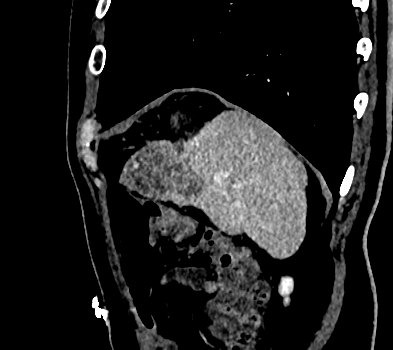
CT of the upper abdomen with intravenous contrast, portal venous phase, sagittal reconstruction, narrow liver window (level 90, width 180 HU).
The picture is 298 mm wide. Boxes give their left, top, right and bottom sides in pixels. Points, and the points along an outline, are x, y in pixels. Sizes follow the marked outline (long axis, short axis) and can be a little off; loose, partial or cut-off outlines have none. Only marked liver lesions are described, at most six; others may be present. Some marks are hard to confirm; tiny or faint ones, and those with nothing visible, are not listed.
{"findings": "A hypoattenuating mass lesion is seen in the right hepatic lobe, subcapsular; it measures about 62 by 40 mm on this plane.", "appearance": "It is hypoattenuating to the liver parenchyma by about 35 HU (70 versus 105 HU). It enhances unevenly, from about 40 to 100 HU.", "position": "Its bounding box is left=121, top=144, right=202, bottom=197.", "impression": "Hypoattenuating mass lesion in the right hepatic lobe, up to 6.2 cm here."}